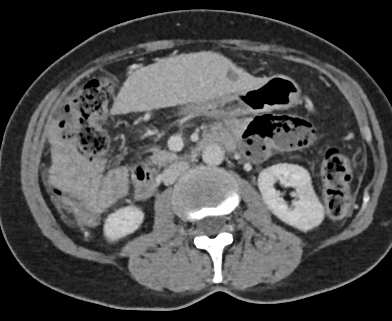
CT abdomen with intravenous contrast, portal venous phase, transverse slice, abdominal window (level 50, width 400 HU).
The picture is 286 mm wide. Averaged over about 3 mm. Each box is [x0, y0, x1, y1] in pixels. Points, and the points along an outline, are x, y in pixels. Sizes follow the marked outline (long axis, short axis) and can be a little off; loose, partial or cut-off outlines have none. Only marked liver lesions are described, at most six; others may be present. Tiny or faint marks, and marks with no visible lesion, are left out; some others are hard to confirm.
Description: This slice shows a hypoattenuating, poorly enhancing lesion in the left lobe, about 10 x 8 mm. It measures about 45 HU against about 105 HU in the liver around it. Its margin is well defined. Position: [227, 69, 238, 80].
Conclusion: Hypoattenuating, poorly enhancing lesion, 1.0 cm, in the left lobe.